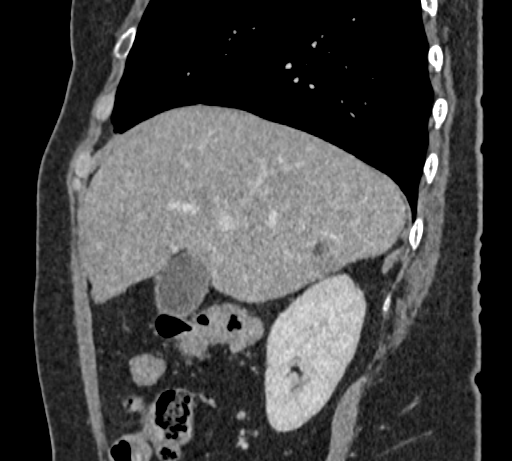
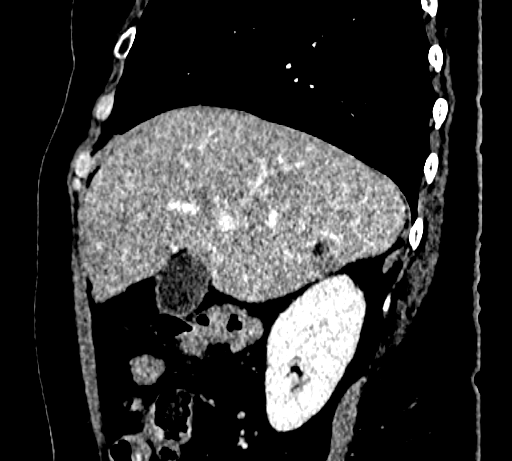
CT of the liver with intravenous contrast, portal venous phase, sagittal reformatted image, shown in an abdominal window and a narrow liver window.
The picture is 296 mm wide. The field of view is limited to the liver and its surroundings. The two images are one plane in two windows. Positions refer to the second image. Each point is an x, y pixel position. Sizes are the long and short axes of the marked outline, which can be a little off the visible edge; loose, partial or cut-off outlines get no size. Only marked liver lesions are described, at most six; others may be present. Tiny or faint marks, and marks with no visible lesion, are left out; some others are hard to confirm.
An ovoid poorly enhancing, hypoattenuating lesion is seen in the right lobe; it measures about 18 x 10 mm on this plane. It is hypoattenuating to the liver parenchyma by about 30 HU (50 versus 80 HU).